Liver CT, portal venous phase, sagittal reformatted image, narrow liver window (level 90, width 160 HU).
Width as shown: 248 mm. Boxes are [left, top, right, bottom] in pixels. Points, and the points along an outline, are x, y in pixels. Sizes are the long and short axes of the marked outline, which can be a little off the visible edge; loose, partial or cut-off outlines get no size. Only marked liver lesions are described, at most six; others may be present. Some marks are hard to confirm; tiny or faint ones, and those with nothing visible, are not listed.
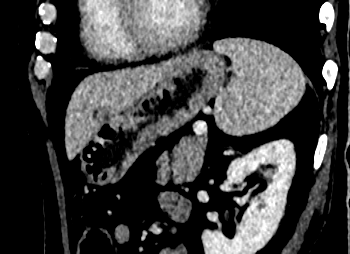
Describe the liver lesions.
This plane shows a hypoattenuating lesion in the left hepatic lobe, about 14 by 13 mm.
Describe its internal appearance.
It measures about 75 HU against about 100 HU in the liver around it.
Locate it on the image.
Outline: 100,106 108,107 110,110 111,117 108,122 98,122 94,119 93,110.